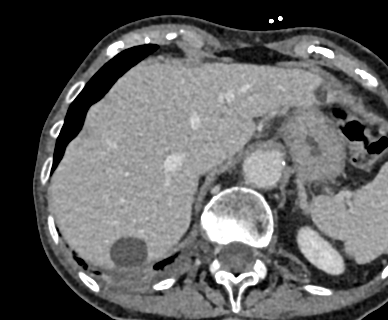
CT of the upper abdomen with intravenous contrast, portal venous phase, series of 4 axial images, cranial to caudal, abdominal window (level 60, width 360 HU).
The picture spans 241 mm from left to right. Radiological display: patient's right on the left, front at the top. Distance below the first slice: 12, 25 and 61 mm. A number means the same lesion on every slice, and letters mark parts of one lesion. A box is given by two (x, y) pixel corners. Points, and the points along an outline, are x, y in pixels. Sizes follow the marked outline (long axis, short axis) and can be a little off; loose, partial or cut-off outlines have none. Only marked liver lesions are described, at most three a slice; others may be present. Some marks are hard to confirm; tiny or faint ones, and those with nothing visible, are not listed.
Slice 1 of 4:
(1) This slice shows a round hypoattenuating lesion in the right lobe, posteriorly, about 2.3 x 2.0 cm. It measures about 10 HU against about 105 HU in the liver around it. It is well circumscribed. Location on the image: (111, 238)-(146, 267).
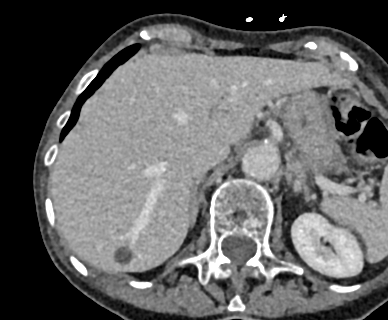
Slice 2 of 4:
(1) A hypoattenuating focal lesion is seen in the right liver lobe, posteriorly. This slice passes near its lower end. It is hypoattenuating to the liver parenchyma by about 100 HU (10 versus 110 HU). It is well defined. It lies at (123, 255).
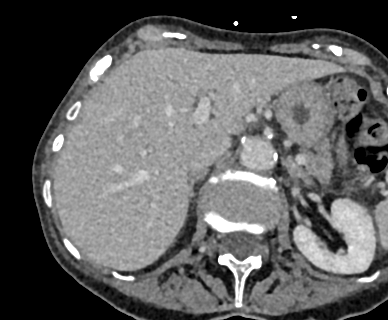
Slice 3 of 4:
No focal liver lesion is marked on this slice. The liver measures about 105 HU.
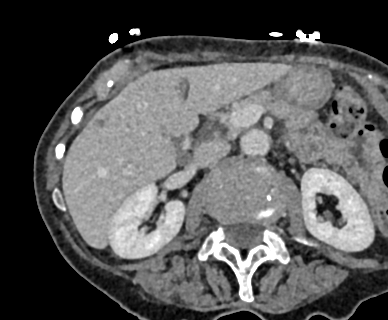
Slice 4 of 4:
(2) A hypoattenuating lesion is seen in the right lobe; it measures about 0.8 x 0.6 cm on this slice. It is too small to characterize. It lies within (95, 117)-(107, 126).
Impression: The scan holds two marked liver lesions in the right lobe. The largest has a longest axial diameter of 23 mm over all slices, spans 25 mm from top to bottom and holds about 5.6 mL.